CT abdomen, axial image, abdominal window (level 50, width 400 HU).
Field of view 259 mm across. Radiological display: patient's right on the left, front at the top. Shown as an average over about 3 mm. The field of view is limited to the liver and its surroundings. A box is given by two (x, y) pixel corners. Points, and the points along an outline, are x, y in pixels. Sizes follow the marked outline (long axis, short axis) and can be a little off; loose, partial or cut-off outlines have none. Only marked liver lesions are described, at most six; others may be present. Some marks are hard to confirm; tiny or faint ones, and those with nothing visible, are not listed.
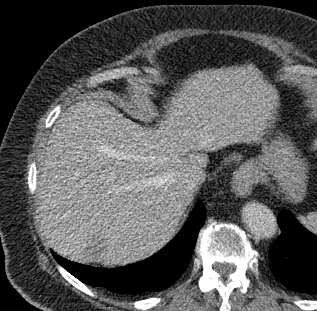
{"findings": "There is a hypoattenuating lesion in the right lobe, posteriorly, measuring about 23 x 18 mm.", "appearance": "It is hypoattenuating to the liver parenchyma by about 30 HU (65 versus 95 HU).", "position": "Its edge follows (94, 234) (104, 239) (106, 250) (99, 259) (87, 260) (83, 255) (83, 251) (86, 246) (87, 240).", "impression": "Hypoattenuating lesion in the right lobe, up to 2.3 cm here."}